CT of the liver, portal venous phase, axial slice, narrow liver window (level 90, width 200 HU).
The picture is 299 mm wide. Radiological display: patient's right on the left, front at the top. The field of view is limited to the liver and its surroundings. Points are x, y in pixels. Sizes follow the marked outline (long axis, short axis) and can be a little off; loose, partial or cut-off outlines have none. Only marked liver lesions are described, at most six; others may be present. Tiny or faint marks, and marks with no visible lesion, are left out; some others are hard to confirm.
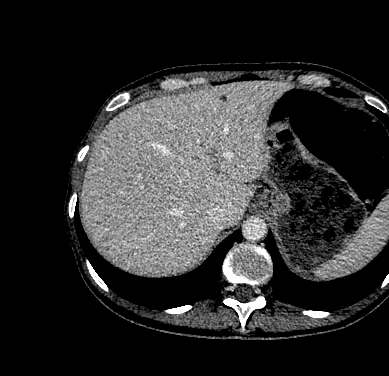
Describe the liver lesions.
A hypoattenuating focal lesion is seen in the left hepatic lobe; it measures about 0.5 cm on this slice. It is too small to characterize.
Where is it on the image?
Position: (223, 97).